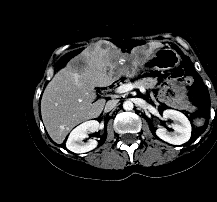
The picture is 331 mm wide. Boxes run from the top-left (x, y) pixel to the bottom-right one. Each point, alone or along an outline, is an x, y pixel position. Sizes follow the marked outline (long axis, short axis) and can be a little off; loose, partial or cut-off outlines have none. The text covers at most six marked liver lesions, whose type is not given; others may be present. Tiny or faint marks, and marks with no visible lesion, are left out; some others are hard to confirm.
Abdominal CT with intravenous contrast, portal venous phase, axial image, narrow liver window (level 80, width 200 HU).
{"findings": "One marked liver lesion appears as two separate parts on this slice. (1a) Large lobulated mildly hypoattenuating part, mainly in the left lobe, at (118, 63). (1b) Round hypoattenuating part, 29 x 27 mm, in the liver, within (70, 55) to (87, 73).", "appearance": "Part 1a measures about 70 HU against about 85 HU in the liver around it. Its outline is notched, as when neighboring lesions touch."}